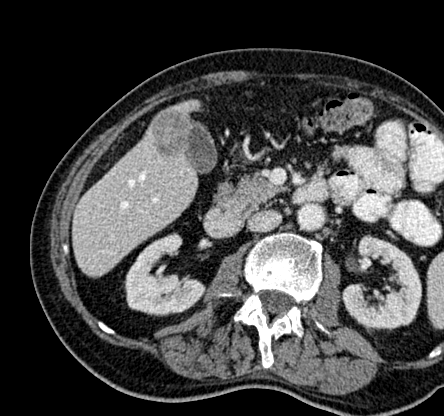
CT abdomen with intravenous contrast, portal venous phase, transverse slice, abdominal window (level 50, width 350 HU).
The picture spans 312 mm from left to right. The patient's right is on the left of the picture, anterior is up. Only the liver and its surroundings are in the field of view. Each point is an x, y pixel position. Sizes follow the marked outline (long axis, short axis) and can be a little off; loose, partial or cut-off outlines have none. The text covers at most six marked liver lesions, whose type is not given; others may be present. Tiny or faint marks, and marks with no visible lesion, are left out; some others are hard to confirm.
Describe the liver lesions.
Hypoattenuating lesion in the liver, subcapsular, about 3.2 x 2.6 cm.
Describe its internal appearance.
Its attenuation is about 65 HU; the adjacent liver is about 115 HU.